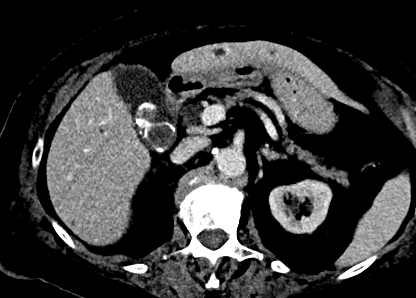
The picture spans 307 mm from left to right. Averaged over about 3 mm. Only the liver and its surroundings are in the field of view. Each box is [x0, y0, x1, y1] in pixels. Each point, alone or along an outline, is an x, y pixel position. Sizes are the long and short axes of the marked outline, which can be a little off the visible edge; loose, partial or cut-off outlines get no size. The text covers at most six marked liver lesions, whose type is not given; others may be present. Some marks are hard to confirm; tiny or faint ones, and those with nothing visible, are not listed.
CT abdomen with intravenous contrast, portal venous phase, axial image, narrow liver window (level 70, width 180 HU).
Findings: This slice shows two marked liver lesions. (1) Hypoattenuating lesion, 8 x 6 mm, in the left hepatic lobe, within [214, 48, 224, 55]. (2) 5 mm hypoattenuating lesion in the left lobe, within [270, 49, 275, 54]. At this size, both are too small to characterize.
Conclusion: Two liver lesions in the left lobe, the largest 8 mm on this slice.